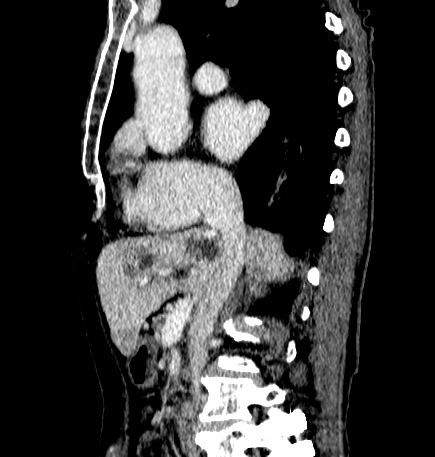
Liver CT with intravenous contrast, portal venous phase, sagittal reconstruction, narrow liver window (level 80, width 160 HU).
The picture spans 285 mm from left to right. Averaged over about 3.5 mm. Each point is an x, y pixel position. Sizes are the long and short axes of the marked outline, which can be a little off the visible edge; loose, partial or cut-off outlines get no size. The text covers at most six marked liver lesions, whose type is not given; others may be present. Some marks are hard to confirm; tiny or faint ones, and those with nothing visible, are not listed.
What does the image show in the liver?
Two marked liver lesions are seen on this plane. (1) Round hypoattenuating lesion, in the liver, at (139, 262). Only its margin lies in this plane. (2) 2.3 x 1.8 cm oval hypoattenuating, poorly enhancing focal lesion in the liver, at (202, 248).
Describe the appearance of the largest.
Lesion 1 measures about 70 HU against about 100 HU in the liver around it. It enhances only in part, measuring from about 35 to 100 HU.